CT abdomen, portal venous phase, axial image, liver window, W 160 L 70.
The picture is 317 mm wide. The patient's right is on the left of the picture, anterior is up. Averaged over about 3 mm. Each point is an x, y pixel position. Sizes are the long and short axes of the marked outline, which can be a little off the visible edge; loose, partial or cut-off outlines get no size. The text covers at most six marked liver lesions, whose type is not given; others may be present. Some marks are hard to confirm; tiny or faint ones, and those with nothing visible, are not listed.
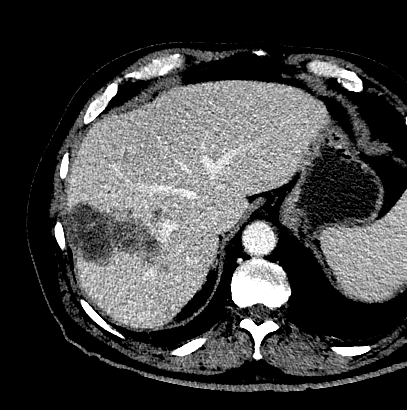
One marked liver lesion appears as two separate parts on this slice. (1a) Lobulated hypoattenuating, poorly enhancing part, 7.9 x 4.0 cm overall, in the right liver lobe, at (94, 235). (1b) 0.7 cm hypoattenuating part in the right hepatic lobe, at (157, 213). Part 1a measures about 40 HU against about 95 HU in the liver around it. It may consist of adjoining lesions.